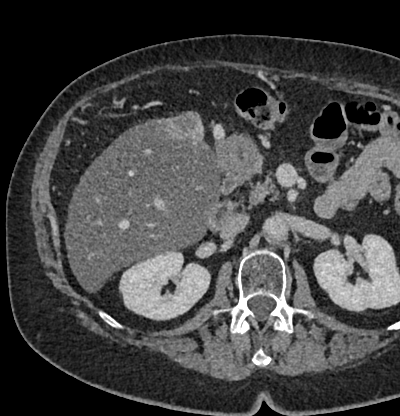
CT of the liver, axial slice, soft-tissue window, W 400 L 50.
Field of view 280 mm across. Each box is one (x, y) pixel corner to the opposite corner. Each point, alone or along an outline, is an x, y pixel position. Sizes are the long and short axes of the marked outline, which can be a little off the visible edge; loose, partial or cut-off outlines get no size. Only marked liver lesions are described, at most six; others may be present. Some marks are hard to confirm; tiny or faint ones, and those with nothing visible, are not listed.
Findings: A lesion is seen in the liver, subcapsular. It is larger on the slices above. Position: (186, 122).
Impression: Lesion in the liver.